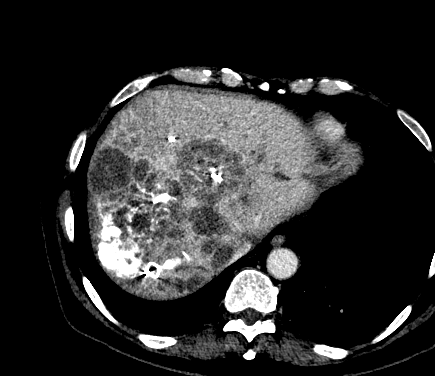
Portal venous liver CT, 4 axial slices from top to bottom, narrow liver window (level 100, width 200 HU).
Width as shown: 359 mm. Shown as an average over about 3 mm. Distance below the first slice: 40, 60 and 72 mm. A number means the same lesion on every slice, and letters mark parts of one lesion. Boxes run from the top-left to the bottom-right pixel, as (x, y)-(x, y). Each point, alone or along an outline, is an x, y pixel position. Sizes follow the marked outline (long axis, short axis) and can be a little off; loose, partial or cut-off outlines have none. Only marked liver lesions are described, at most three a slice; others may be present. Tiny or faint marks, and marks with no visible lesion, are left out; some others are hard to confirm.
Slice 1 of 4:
(1) A large heterogeneous lesion is seen in the liver. It contains markedly hyperattenuating material (over 300 HU) at (108, 258). Position: (158, 235).
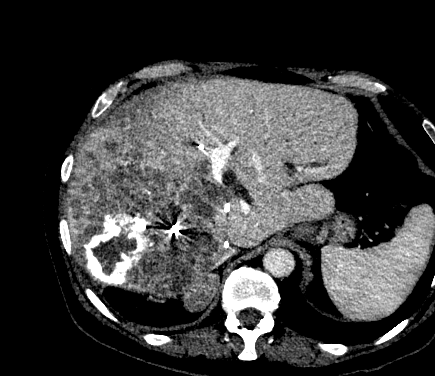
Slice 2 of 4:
(1) A large lobulated heterogeneous lesion is seen mainly in the right lobe. It could be a cluster of lesions or two adjacent lesions that have merged. A markedly hyperattenuating focus of over 300 HU lies within it at (93, 264). Location on the image: (141, 245).
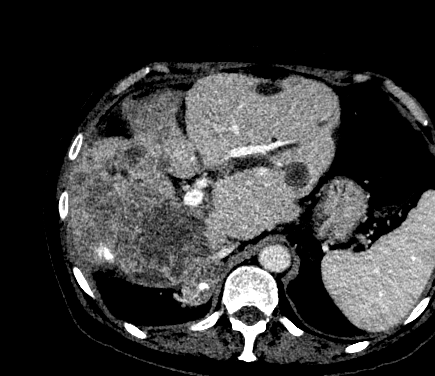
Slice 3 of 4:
At least four marked liver lesions are seen on this slice. (1) Large lobulated hypoattenuating lesion mostly in the right hepatic lobe, at (123, 223). (2) 24 by 22 mm round poorly enhancing, hypoattenuating lesion in the left hepatic lobe, within (284, 162)-(309, 190). (3) 20 by 13 mm hypoattenuating focal lesion in the left hepatic lobe, abutting the liver capsule, within (256, 80)-(280, 95). Lesion 1 measures about 75 HU against about 105 HU in the liver around it. Its attenuation is heterogeneous, from about 40 to 110 HU.
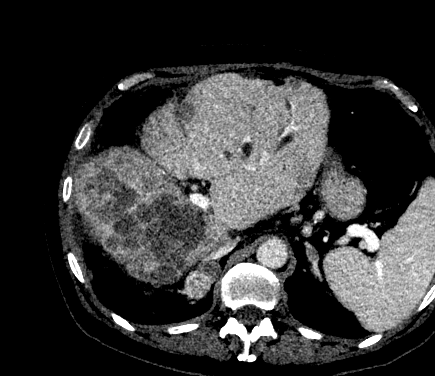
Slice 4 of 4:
This slice shows at least four marked areas, which belong to at least three liver lesions. (1a) Lobulated hypoattenuating part mostly in the right hepatic lobe, 113 by 74 mm overall, within (83, 168)-(208, 284). (4) 16 by 15 mm round hypoattenuating focal lesion in the left hepatic lobe, within (176, 103)-(194, 121). (5) 12 by 9 mm ovoid hypoattenuating lesion in the left hepatic lobe, subcapsular, within (288, 77)-(301, 87). Part 1a's attenuation is about 60 HU; the adjacent liver is about 100 HU. It is partially enhancing, ranging from about 35 to 100 HU.
Conclusion: These slices show six marked liver lesions in both lobes.